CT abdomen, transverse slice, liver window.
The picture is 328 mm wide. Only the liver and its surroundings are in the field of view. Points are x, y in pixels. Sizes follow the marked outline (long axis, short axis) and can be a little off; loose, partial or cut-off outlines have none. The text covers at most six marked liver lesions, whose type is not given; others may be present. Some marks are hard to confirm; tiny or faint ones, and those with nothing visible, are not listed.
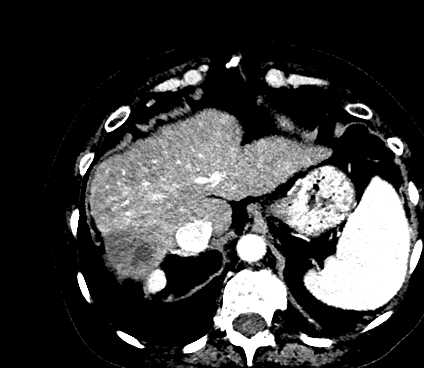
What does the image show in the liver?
Two focal liver lesions are marked on this slice. (1) Lesion, in the liver, at (128, 249). (2) Hyperattenuating focal lesion in the liver, subcapsular, at (156, 282).